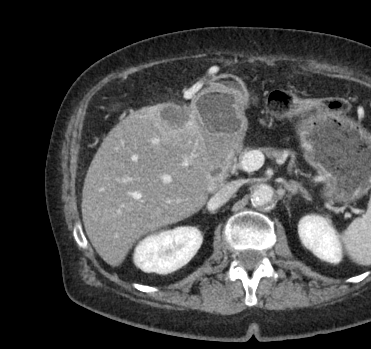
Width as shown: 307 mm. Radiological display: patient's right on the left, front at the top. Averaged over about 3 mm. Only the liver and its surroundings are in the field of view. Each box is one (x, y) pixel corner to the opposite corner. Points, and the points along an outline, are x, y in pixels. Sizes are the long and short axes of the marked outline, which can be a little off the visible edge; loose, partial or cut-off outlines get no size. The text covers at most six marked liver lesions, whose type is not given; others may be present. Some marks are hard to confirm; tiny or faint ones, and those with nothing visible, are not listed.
CT abdomen, axial image, soft-tissue window.
FINDINGS: A hypoattenuating focal lesion is seen in the liver; it measures about 2.5 x 2.0 cm on this slice. Its attenuation is about 35 HU; the adjacent liver is about 95 HU. Location on the image: (160, 104) to (189, 127).
IMPRESSION: Hypoattenuating focal lesion in the liver, 2.5 cm on this slice.